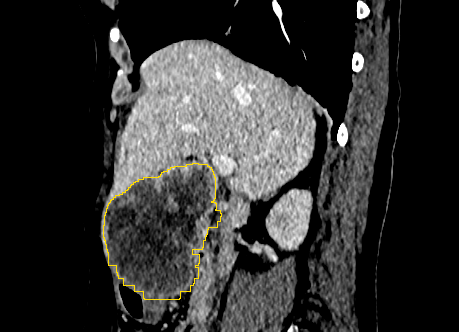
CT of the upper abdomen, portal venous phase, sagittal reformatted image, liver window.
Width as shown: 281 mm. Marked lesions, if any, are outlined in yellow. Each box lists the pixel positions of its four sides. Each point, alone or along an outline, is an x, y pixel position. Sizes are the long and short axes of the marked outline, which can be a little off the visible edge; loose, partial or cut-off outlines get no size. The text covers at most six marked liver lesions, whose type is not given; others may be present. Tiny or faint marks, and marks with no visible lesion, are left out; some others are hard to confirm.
{"findings": "A hypoattenuating lesion is seen in the liver; it measures about 90 x 63 mm on this plane.", "appearance": "It measures about 40 HU against about 90 HU in the liver around it. It enhances only in part, measuring from about 15 to 75 HU.", "impression": "Hypoattenuating lesion in the liver, 9.0 cm on this plane."}